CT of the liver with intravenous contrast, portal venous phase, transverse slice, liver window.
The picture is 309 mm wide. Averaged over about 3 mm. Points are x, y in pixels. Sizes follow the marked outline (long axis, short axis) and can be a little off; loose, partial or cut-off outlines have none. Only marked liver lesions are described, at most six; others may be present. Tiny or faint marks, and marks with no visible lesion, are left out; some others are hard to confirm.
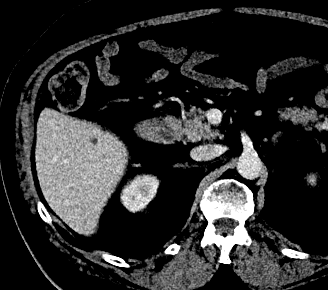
- Findings: Hypoattenuating lesion in the right lobe, about 8 mm. It is too small to characterize.
- Position: It lies at (94, 141).
- Impression: Hypoattenuating lesion in the right lobe, up to 8 mm here.